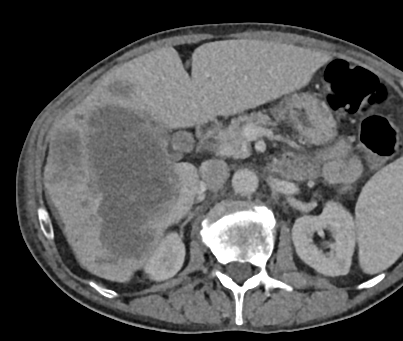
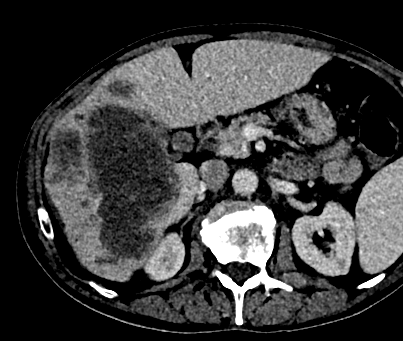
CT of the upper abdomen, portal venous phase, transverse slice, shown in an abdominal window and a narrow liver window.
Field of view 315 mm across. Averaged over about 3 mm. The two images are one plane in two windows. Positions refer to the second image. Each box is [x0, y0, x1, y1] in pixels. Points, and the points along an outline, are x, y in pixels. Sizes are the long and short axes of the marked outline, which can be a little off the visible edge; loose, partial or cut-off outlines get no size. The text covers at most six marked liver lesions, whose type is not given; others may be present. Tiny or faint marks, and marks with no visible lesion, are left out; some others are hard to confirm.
- Findings: There are three marked areas on this slice; they are parts of two liver lesions. (1a) Hypoattenuating, poorly enhancing part, 12.5 x 9.8 cm overall, mostly in the right hepatic lobe, outline 108,104 141,112 161,128 165,150 179,179 179,193 165,213 148,222 157,238 148,255 101,263 106,253 99,238 100,195 90,189 86,174 75,180 50,181 57,167 50,156 49,139 62,126 83,133 90,113. (2) Hypoattenuating, poorly enhancing focal lesion in the right hepatic lobe, anteriorly, at (119, 88). It is larger on the slices below. (1b) 0.7 cm hypoattenuating part in the right liver lobe, outline 85,199 89,199 89,203 86,206 82,204 82,202.
- Appearance: Part 1a is hypoattenuating to the liver parenchyma by about 50 HU (35 versus 85 HU). It may consist of adjoining lesions.
- Impression: Multiple liver lesions in the right lobe, up to 12.5 cm here. All are hypoattenuating to the liver.